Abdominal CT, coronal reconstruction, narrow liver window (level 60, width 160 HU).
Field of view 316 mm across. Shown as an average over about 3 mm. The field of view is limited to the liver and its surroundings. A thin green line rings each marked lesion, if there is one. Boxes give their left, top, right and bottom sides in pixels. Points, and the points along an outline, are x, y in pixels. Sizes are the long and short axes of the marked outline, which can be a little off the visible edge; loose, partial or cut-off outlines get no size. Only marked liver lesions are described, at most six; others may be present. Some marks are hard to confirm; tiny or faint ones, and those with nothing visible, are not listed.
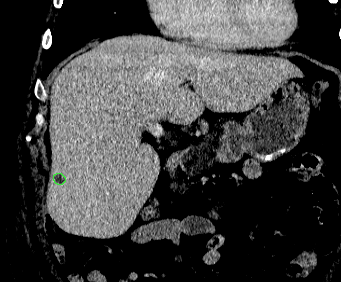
This plane shows a round hypoattenuating focal lesion in the right liver lobe, about 10 by 9 mm. It is hypoattenuating to the liver parenchyma by about 60 HU (15 versus 75 HU). It is well defined.